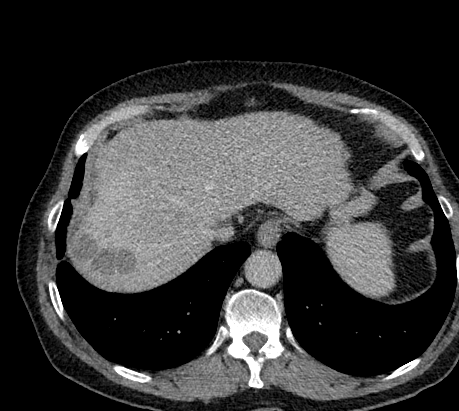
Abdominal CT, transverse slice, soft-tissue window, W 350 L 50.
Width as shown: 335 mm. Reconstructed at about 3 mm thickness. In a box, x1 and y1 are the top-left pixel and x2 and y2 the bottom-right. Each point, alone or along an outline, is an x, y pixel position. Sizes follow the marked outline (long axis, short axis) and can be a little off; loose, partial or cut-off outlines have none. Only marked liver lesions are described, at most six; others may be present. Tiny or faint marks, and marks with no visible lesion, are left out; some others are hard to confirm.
FINDINGS: There is a lobulated hypoattenuating mass lesion in the right liver lobe, measuring about 52 by 21 mm overall. It measures about 40 HU against about 85 HU in the liver around it. It could be a cluster of lesions or two adjacent lesions that have merged. Location on the image: x1=69 y1=234 x2=135 y2=275.
Impression: Lobulated hypoattenuating mass lesion in the right liver lobe, 5.2 cm on this slice.